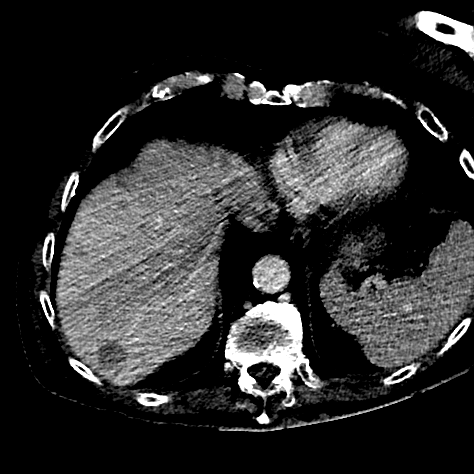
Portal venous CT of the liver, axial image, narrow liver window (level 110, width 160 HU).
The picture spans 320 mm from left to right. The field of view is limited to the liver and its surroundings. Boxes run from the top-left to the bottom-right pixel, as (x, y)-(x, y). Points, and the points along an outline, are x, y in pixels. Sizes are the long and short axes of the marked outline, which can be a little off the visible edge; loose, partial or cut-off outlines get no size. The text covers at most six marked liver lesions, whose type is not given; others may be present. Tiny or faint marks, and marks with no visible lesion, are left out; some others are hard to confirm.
- Findings: There is a rounded hypoattenuating focal lesion in the right hepatic lobe, toward the back, measuring about 2.1 x 1.9 cm.
- Appearance: Its attenuation is about 80 HU; the adjacent liver is about 120 HU.
- Position: Its edge follows (107, 341) (116, 342) (123, 348) (125, 352) (124, 360) (111, 371) (103, 370) (98, 362) (98, 350).
- Impression: Rounded hypoattenuating focal lesion in the right hepatic lobe, 2.1 cm on this slice.